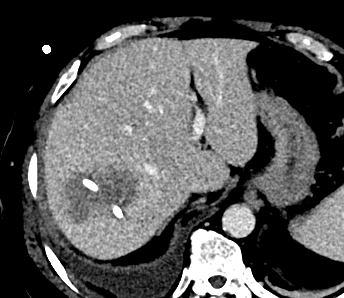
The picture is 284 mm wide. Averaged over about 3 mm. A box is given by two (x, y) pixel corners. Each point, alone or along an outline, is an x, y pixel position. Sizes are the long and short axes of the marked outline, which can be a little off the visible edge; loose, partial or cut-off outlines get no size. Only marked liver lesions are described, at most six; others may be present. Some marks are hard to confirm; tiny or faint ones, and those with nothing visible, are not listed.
CT of the upper abdomen, portal venous phase, transverse slice, narrow liver window (level 80, width 180 HU).
Findings: This slice shows an oval hypoattenuating lesion in the right lobe, about 67 by 40 mm. Its attenuation is about 70 HU; the adjacent liver is about 105 HU. Its attenuation is heterogeneous, from about 50 to 115 HU. It contains markedly hyperattenuating material (over 1000 HU) at (90, 184). Position: (61, 165)-(139, 223).
Conclusion: Oval hypoattenuating lesion in the right lobe, 6.7 cm on this slice.